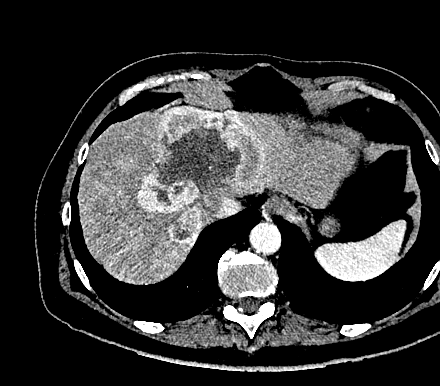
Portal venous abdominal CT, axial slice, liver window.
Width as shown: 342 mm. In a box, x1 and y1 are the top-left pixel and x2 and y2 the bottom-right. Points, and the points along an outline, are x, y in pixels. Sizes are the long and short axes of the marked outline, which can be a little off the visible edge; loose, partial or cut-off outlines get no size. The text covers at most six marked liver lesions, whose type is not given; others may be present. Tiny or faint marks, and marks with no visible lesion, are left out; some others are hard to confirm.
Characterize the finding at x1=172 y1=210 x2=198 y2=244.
Heterogeneously enhancing lesion mainly in the right lobe, subcapsular, about 28 by 22 mm. It enhances only in part, measuring from about 35 to 135 HU.
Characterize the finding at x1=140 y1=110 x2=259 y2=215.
Heterogeneously enhancing lesion in the liver, about 100 by 86 mm. It is partially enhancing, ranging from about 15 to 125 HU.